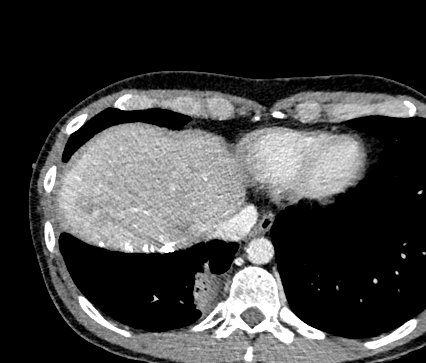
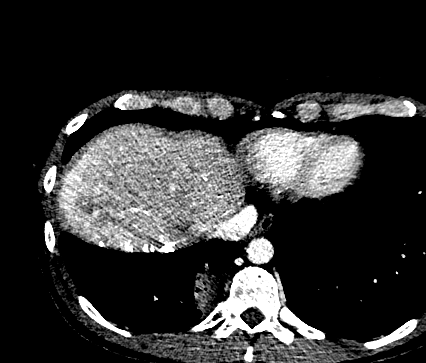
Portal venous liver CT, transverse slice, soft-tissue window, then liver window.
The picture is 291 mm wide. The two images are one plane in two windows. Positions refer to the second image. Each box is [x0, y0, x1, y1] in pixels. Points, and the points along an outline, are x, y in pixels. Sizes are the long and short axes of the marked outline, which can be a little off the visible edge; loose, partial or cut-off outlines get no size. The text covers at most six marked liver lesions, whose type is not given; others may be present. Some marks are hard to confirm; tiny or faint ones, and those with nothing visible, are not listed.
On this image: A hypoattenuating focal lesion is seen in the right liver lobe, posteriorly. It measures about 85 HU against about 115 HU in the liver around it. Position: (178, 230).
Summary: Hypoattenuating focal lesion in the right liver lobe on this slice.